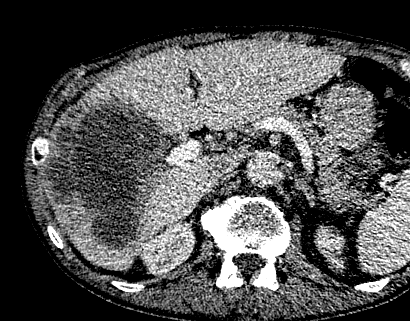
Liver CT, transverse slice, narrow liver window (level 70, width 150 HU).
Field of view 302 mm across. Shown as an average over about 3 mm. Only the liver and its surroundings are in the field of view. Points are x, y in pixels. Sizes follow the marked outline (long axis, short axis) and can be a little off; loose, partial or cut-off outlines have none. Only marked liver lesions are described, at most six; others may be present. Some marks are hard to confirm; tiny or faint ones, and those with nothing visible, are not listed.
{"findings": "Hypoattenuating lesion in the right lobe, about 110 x 98 mm.", "appearance": "Its attenuation is about 35 HU; the adjacent liver is about 85 HU.", "impression": "Hypoattenuating lesion, 11.0 cm, in the right lobe."}